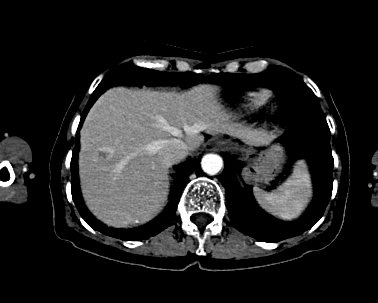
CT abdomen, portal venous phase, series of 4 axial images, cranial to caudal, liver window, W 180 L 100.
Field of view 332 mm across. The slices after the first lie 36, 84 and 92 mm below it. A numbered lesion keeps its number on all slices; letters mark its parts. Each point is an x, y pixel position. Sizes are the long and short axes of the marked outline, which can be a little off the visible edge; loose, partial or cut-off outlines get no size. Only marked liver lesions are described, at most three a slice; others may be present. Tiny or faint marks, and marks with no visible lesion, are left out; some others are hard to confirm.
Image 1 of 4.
(1) A hypoattenuating lesion is seen in the right liver lobe. It lies at (102, 154).
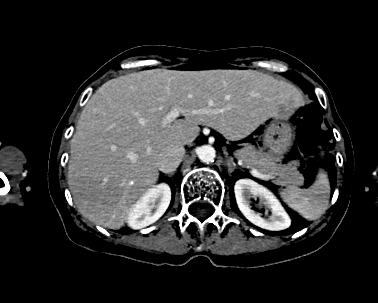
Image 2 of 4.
(2) A slightly hypoattenuating lesion is seen in the left liver lobe; it measures about 17 by 11 mm on this slice. Its attenuation is about 95 HU; the adjacent liver is about 110 HU. It lies at (286, 109).
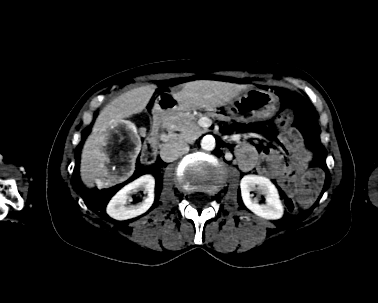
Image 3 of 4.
(3) A hypoattenuating mass lesion is seen in the right lobe. Its attenuation is about 50 HU; the adjacent liver is about 115 HU. It enhances only in part, measuring from about 25 to 85 HU. It lies at (119, 147).
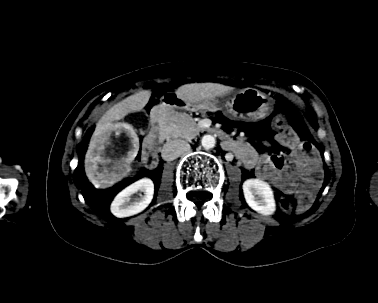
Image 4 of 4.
(3) An ovoid hypoattenuating lesion is seen in the right hepatic lobe; it measures about 49 by 38 mm on this slice. It is hypoattenuating to the liver parenchyma by about 30 HU (80 versus 110 HU). It is partially enhancing, ranging from about 25 to 115 HU.
Summary: Three marked liver lesions are seen on these slices in both lobes.